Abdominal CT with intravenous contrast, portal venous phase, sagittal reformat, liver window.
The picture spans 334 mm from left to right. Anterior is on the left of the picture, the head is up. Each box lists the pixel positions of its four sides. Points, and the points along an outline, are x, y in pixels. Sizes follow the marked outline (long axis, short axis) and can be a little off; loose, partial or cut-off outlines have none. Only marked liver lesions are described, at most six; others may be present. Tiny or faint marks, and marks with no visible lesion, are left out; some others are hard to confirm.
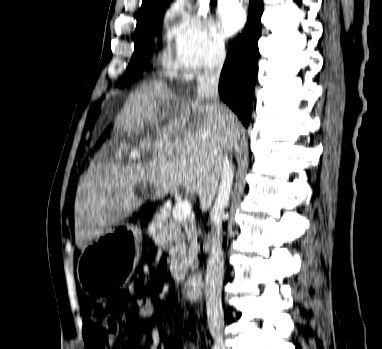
Description: Two focal liver lesions are marked on this plane. (1) Large hypoattenuating lesion, mostly in the left hepatic lobe, at (176, 113). (2) 2.0 x 1.9 cm hypoattenuating, poorly enhancing lesion in the left liver lobe, within left=134, top=180, right=155, bottom=199. Lesion 1 is hypoattenuating to the liver parenchyma by about 25 HU (55 versus 80 HU). It could be a cluster of lesions or two adjacent lesions that have merged.
IMPRESSION: Two liver lesions in the left lobe on this plane.